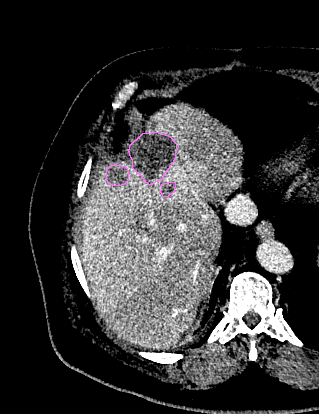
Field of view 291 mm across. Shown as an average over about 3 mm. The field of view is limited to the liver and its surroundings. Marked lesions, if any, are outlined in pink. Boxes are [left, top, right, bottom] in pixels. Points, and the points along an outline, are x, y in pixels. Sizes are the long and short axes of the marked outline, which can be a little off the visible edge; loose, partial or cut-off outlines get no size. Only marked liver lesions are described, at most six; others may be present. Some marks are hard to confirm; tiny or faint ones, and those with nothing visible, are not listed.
Abdominal CT, transverse slice, liver window, W 160 L 60.
One marked liver lesion appears as three separate parts on this slice. (1a) Hypoattenuating part, 47 by 42 mm, in the liver, at (152, 154). (1b) 20 by 19 mm hypoattenuating part in the right lobe, at (116, 175). (1c) Oval hypoattenuating part, 15 by 11 mm, in the right liver lobe, at (167, 189). Part 1a is hypoattenuating to the liver parenchyma by about 50 HU (30 versus 80 HU).